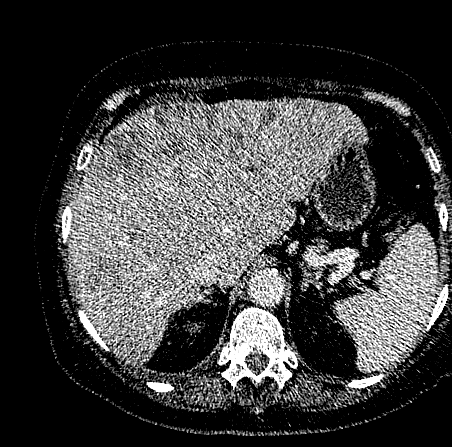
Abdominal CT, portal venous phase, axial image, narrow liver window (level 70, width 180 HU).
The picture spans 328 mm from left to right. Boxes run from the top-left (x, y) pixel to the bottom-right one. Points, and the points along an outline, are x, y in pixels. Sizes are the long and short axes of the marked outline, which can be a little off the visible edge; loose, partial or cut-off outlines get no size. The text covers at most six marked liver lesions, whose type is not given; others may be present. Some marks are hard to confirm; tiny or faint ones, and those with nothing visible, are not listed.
- Findings: This slice shows at least five marked areas, which belong to at least two liver lesions. (1a) Hypoattenuating part mainly in the right lobe, at (122, 156). (2) Mildly hypoattenuating lesion, in the right lobe, at (102, 279). (1b) Part in the left liver lobe, subcapsular, at (267, 113). (1c) 14 by 12 mm hypoattenuating part in the liver, outline 159,108 166,108 171,113 168,122 164,125 159,125 154,118 154,111. (1d) Hypoattenuating part in the left liver lobe, at (237, 137).
- Appearance: Part 1a's attenuation is about 70 HU; the adjacent liver is about 90 HU.
- Impression: Multiple liver lesions in both lobes.